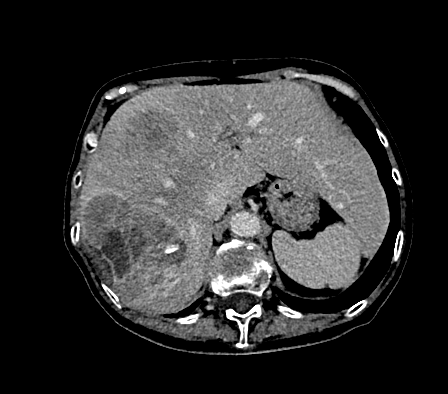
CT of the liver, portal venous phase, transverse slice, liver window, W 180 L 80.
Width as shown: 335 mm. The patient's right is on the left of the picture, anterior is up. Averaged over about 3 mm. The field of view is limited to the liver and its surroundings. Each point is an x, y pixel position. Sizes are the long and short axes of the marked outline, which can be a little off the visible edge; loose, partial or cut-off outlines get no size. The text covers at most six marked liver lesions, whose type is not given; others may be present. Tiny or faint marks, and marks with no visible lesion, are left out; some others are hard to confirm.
Description: This slice shows two marked liver lesions. (1) 84 by 57 mm hypoattenuating lesion in the right lobe, at (140, 246). (2) Mildly hypoattenuating lesion, in the liver, at (155, 135). This slice passes near its upper end. Lesion 1 is hypoattenuating to the liver parenchyma by about 20 HU (60 versus 80 HU). It enhances only in part, measuring from about 30 to 85 HU.
Conclusion: Multiple liver lesions.